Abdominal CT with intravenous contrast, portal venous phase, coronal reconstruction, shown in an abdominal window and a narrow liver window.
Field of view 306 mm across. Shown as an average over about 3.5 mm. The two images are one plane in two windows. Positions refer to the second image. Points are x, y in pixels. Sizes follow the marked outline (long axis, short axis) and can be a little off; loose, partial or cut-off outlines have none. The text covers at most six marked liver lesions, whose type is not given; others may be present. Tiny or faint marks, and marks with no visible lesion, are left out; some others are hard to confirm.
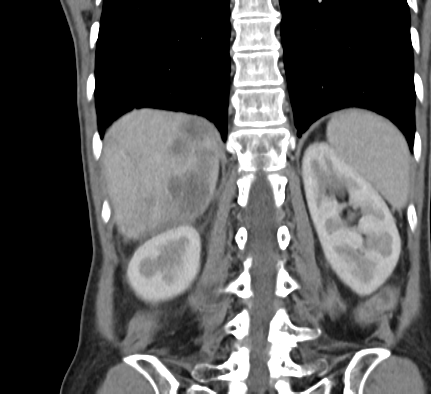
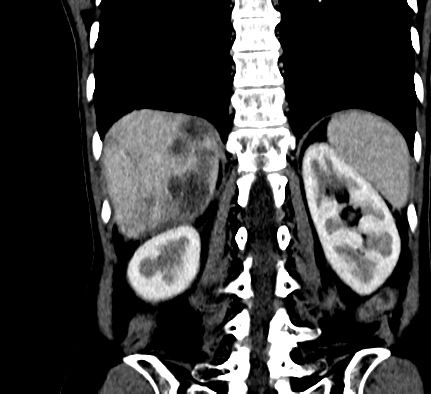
Description: This plane shows a hypoattenuating, poorly enhancing lesion mainly in the right lobe, subcapsular, about 73 x 33 mm overall. It measures about 55 HU against about 90 HU in the liver around it. Its outline is notched, as when neighboring lesions touch.
IMPRESSION: Hypoattenuating, poorly enhancing lesion mainly in the right lobe, 7.3 cm on this plane.